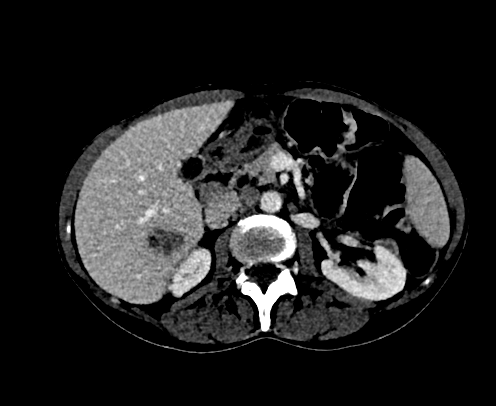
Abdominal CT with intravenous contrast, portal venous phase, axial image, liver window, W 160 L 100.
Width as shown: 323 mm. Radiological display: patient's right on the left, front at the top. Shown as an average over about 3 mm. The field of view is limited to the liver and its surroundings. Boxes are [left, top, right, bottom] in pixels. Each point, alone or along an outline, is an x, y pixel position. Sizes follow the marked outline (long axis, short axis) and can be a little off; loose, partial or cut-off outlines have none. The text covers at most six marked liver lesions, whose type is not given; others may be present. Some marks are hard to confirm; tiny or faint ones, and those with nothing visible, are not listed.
On this image: Ovoid poorly enhancing, hypoattenuating lesion in the right lobe, about 23 by 17 mm. It measures about 60 HU against about 105 HU in the liver around it. Position: [147, 227, 182, 254].
IMPRESSION: Ovoid poorly enhancing, hypoattenuating lesion in the right lobe, up to 2.3 cm here.